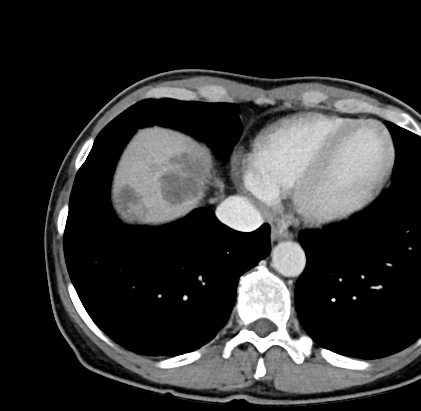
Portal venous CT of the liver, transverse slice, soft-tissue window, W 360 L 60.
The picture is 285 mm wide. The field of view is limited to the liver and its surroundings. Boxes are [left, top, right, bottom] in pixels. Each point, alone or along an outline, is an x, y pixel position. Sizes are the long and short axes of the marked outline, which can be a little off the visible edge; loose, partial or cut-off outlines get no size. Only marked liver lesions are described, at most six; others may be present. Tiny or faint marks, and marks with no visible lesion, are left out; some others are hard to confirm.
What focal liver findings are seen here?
Two focal liver lesions are marked on this slice. (1) 38 by 25 mm oval hypoattenuating, poorly enhancing lesion in the liver, outline 184,152 193,153 201,157 204,161 204,171 199,180 196,191 182,202 171,204 163,197 160,177 169,168 170,158. (2) Hypoattenuating, poorly enhancing focal lesion in the right liver lobe, at (127, 199). It is larger on the slices below.
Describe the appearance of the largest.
Lesion 1 measures about 50 HU against about 105 HU in the liver around it.